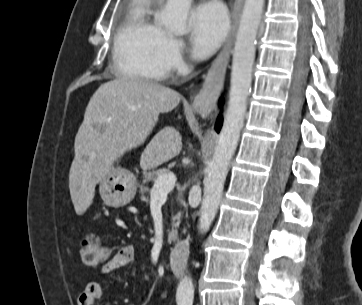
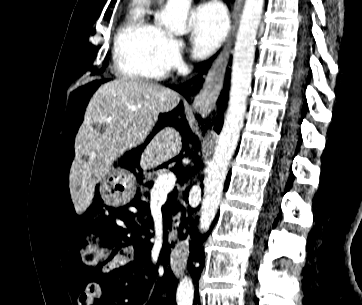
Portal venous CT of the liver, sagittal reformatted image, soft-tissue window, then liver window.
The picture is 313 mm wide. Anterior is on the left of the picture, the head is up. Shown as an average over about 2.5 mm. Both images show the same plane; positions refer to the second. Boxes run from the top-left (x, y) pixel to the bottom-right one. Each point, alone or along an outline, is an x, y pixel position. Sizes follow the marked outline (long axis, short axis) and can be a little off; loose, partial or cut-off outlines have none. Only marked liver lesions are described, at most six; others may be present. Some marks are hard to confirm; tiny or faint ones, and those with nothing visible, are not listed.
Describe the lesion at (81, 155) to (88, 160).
Hypoattenuating focal lesion in the left hepatic lobe, about 7 mm. It is too small to characterize.
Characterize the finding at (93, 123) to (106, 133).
Poorly enhancing, hypoattenuating focal lesion in the left hepatic lobe, about 12 x 10 mm. It measures about 50 HU against about 85 HU in the liver around it.